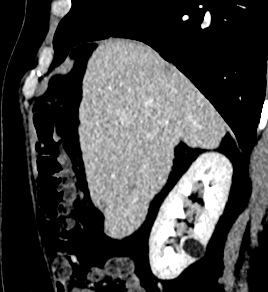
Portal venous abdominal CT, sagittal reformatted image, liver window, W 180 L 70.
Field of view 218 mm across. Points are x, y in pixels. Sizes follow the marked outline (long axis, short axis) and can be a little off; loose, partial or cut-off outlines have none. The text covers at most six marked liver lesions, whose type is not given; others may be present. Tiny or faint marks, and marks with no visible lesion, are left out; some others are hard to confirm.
Description: There is a hypoattenuating focal lesion in the right lobe, measuring about 7 mm. It lies at (166, 68).
IMPRESSION: Hypoattenuating focal lesion, 7 mm, in the right lobe.